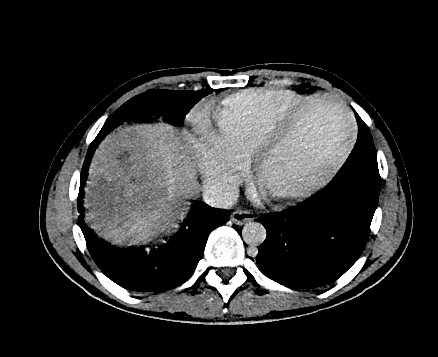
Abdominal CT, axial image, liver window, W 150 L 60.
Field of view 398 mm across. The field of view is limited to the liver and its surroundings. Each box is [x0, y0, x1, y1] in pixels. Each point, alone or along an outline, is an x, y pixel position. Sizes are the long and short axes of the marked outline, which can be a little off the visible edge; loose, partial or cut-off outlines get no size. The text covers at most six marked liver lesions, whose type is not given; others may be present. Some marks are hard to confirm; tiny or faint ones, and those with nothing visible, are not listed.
Findings: A large nearly isoattenuating lesion is seen mostly in the right hepatic lobe. Its attenuation is about 55 HU; the adjacent liver is about 60 HU. Position: (126, 177).
Conclusion: Large nearly isoattenuating lesion mostly in the right hepatic lobe on this slice.